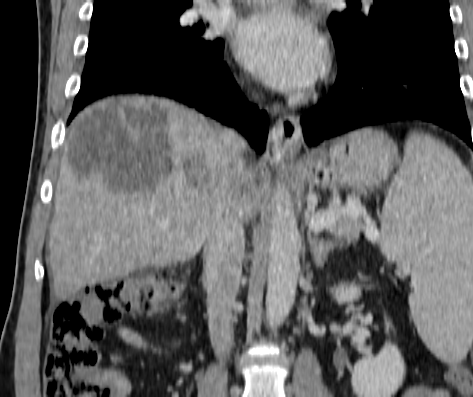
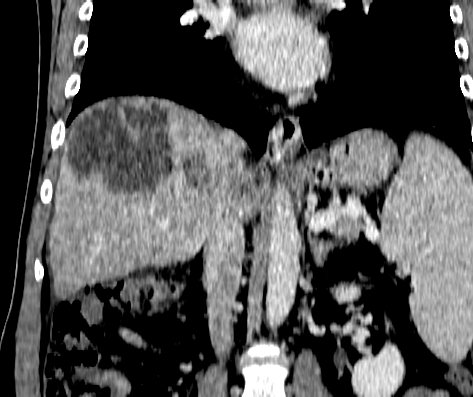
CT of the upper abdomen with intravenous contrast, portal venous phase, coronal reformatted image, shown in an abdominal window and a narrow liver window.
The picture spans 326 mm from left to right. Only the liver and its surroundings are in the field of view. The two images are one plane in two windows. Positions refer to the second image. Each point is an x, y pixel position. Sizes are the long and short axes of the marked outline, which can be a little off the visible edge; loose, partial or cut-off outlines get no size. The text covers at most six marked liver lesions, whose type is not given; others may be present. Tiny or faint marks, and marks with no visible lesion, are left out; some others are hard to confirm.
One marked liver lesion appears as three separate parts on this plane. (1a) 76 by 73 mm hypoattenuating part in the right liver lobe, at (132, 154). (1b) Hypoattenuating part mainly in the right lobe, at (201, 174). (1c) Mildly hypoattenuating part in the liver, at (241, 189). Part 1a measures about 25 HU against about 80 HU in the liver around it.